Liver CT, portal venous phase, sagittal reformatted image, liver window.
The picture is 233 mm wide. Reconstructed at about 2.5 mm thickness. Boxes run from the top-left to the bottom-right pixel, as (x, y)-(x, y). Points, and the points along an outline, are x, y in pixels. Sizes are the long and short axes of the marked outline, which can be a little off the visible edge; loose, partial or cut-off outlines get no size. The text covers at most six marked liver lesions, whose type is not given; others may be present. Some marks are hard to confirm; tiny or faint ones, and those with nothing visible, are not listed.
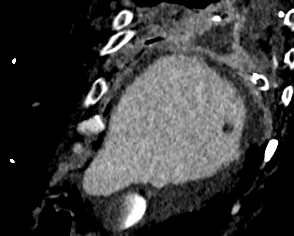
FINDINGS: Round hypoattenuating lesion in the right lobe, about 1.1 x 0.9 cm. It measures about 30 HU against about 90 HU in the liver around it. It is well circumscribed. Its bounding box is (223, 121)-(233, 133).
IMPRESSION: Round hypoattenuating lesion in the right lobe, 1.1 cm on this plane.